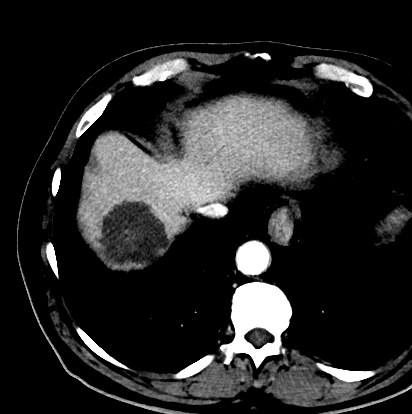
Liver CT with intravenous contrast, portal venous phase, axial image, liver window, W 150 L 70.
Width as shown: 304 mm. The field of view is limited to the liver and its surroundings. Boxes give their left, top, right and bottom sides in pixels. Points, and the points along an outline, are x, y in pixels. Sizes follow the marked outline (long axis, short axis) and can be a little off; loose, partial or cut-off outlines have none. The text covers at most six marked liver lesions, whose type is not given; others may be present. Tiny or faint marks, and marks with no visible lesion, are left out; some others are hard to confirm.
- Findings: This slice shows a rounded hypoattenuating mass in the right liver lobe, about 50 by 47 mm.
- Appearance: Its attenuation is about 25 HU; the adjacent liver is about 90 HU.
- Position: left=99, top=202, right=165, bottom=262.
- Impression: Rounded hypoattenuating mass in the right liver lobe, up to 5.0 cm here.